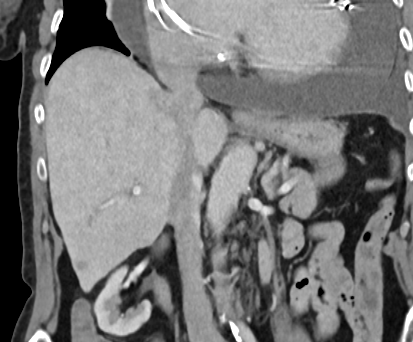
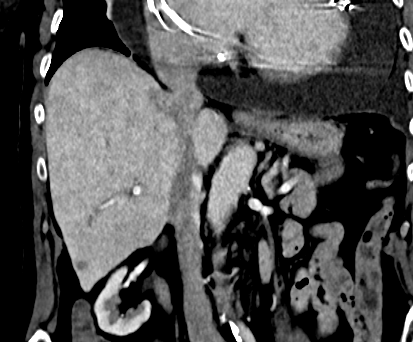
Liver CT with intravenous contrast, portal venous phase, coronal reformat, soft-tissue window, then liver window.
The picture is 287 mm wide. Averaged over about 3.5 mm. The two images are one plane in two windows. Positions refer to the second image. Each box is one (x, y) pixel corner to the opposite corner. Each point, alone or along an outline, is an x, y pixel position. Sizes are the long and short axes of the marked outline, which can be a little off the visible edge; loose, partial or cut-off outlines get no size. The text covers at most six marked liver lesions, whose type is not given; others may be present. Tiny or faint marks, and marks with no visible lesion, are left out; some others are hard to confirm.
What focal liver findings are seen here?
This plane shows a hypoattenuating lesion in the right lobe, about 0.9 x 0.7 cm. It is too small to characterize.
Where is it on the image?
Its edge follows 80,260 87,263 86,267 83,269 76,267 76,263.